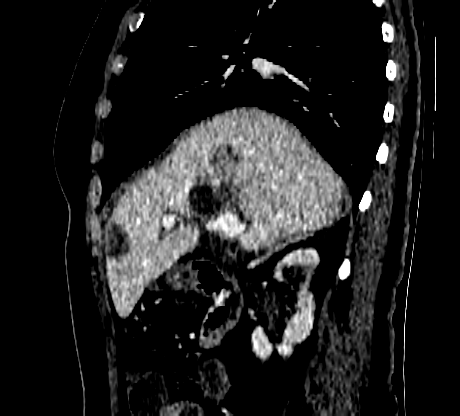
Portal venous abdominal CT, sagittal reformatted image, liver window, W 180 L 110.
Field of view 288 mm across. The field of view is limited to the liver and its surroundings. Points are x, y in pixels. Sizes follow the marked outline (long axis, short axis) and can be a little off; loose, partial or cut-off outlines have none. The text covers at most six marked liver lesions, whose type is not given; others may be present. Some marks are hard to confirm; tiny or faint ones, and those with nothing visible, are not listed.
Two focal liver lesions are marked on this plane. (1) Hypoattenuating mass lesion in the liver, at (207, 201). (2) 22 by 15 mm oval poorly enhancing, hypoattenuating lesion in the liver, at (118, 244). Lesion 1 measures about 50 HU against about 130 HU in the liver around it. It enhances only in part. It could be a cluster of lesions or two adjacent lesions that have merged.